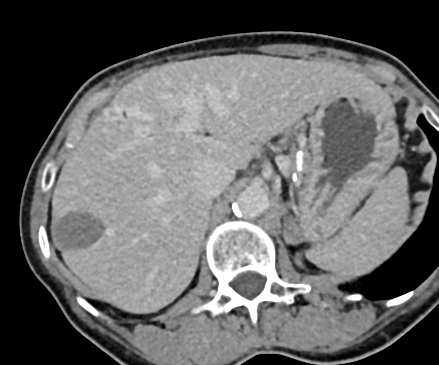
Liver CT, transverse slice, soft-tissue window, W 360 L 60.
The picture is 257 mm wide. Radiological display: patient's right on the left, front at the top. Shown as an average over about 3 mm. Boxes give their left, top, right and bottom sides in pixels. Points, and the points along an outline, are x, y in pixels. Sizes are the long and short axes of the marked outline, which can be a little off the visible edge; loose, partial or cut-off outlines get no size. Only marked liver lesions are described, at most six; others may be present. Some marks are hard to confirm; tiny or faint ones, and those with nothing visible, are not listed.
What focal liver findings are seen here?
This slice shows an ovoid hypoattenuating lesion in the right liver lobe, about 29 x 22 mm.
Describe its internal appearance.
Its attenuation is about 50 HU; the adjacent liver is about 110 HU. Its margin is well defined.
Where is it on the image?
Location on the image: left=55, top=212, right=103, bottom=248.